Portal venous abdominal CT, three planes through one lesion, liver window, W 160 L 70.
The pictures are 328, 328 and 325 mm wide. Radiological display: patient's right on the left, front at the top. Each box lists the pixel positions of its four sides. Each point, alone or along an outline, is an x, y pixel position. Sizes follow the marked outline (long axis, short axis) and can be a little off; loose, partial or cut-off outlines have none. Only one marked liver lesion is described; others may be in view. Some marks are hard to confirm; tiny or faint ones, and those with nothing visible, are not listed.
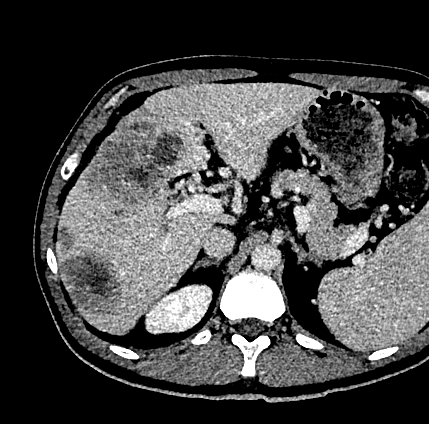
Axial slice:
An oval hypoattenuating, poorly enhancing lesion is seen in the right lobe, abutting the liver capsule; it measures about 17 x 11 mm on this slice. It is hypoattenuating to the liver parenchyma by about 30 HU (60 versus 90 HU). Outline: (62, 228) (66, 228) (72, 236) (72, 245) (69, 248) (65, 248) (59, 242) (59, 231).
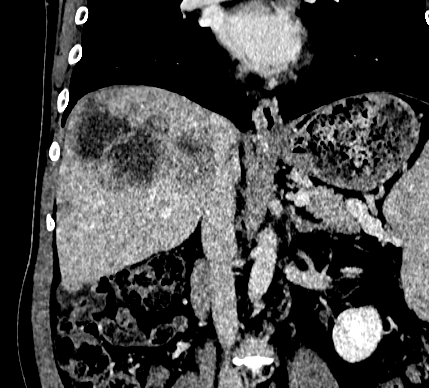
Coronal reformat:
12 x 11 mm. Its outline runs through (63, 201) (71, 202) (73, 206) (72, 211) (67, 213) (62, 213) (59, 211) (59, 204).
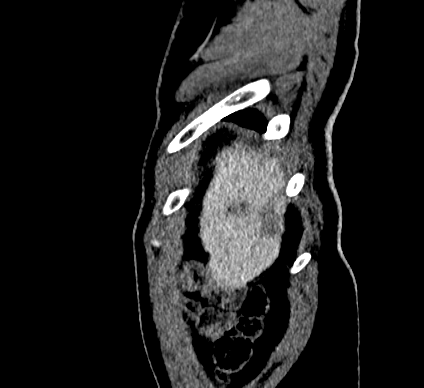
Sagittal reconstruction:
16 x 10 mm. Its edge follows (236, 201) (246, 202) (247, 209) (245, 212) (237, 213) (236, 215) (234, 213) (228, 212) (227, 209) (229, 206).
Conclusion: The lesion spans 11 mm transverse, 17 mm anteroposterior and 11 mm craniocaudal, volume about 1 mL.